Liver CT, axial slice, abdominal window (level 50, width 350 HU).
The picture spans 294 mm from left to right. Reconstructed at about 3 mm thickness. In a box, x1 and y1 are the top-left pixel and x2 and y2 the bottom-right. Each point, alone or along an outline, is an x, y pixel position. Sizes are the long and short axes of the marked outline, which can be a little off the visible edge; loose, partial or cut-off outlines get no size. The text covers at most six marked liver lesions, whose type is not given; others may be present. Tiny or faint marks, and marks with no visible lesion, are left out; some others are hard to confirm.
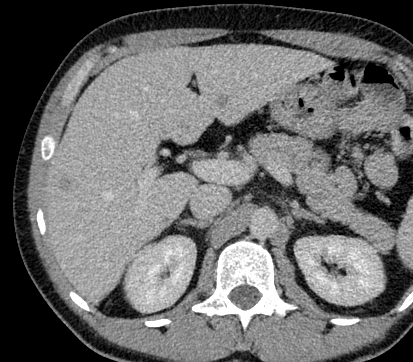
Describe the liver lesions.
Two focal liver lesions are marked on this slice. (1) Round hypoattenuating lesion, 13 x 12 mm, in the right liver lobe, outline 64,175 73,180 73,186 68,191 61,191 56,186 57,180. (2) 12 x 10 mm round hypoattenuating focal lesion in the left lobe, outline 220,94 227,95 229,98 228,103 224,107 219,107 214,103 216,97.
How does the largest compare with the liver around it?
Lesion 1's attenuation is about 70 HU; the adjacent liver is about 95 HU.